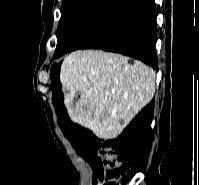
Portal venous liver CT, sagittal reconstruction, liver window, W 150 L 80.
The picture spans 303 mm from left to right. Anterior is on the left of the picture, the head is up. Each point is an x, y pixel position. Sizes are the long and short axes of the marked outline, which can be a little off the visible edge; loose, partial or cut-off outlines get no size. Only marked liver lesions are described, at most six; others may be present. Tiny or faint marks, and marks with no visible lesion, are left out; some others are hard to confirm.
Description: This plane shows at least five marked liver lesions. (1) Hypoattenuating focal lesion, in the right lobe, at (78, 101). (2) 12 by 12 mm poorly enhancing, hypoattenuating lesion in the right liver lobe, posteriorly, subcapsular, at (131, 61). (3) 10 by 8 mm hypoattenuating lesion in the right liver lobe, at (121, 121). (4) 8 mm hypoattenuating lesion in the right hepatic lobe, toward the front, at (65, 89). (5) Hypoattenuating lesion, in the right lobe, at (100, 118). Only its margin lies in this plane. Lesion 1 is hypoattenuating to the liver parenchyma by about 25 HU (80 versus 105 HU).
IMPRESSION: Multiple liver lesions in the right lobe. All are hypoattenuating to the liver.